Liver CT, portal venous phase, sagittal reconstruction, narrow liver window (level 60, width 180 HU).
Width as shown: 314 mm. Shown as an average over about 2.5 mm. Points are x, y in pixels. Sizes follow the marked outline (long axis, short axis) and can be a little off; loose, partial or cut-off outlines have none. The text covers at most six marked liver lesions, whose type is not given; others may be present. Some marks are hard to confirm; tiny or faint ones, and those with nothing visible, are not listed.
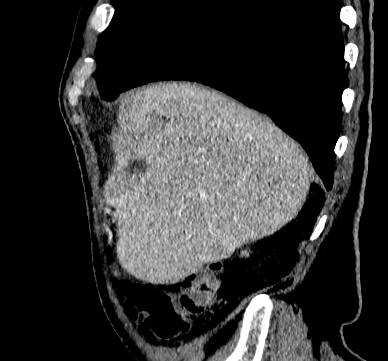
Findings: This plane shows at least two marked liver lesions. (1) Hypoattenuating, poorly enhancing focal lesion, in the right lobe, at (134, 171). (2) Hypoattenuating lesion, in the right lobe, at (162, 118). Lesion 1's attenuation is about 40 HU; the adjacent liver is about 80 HU.
IMPRESSION: Multiple liver lesions in the right lobe.